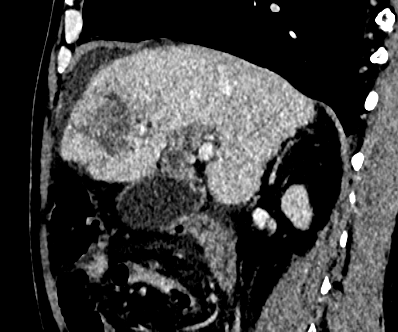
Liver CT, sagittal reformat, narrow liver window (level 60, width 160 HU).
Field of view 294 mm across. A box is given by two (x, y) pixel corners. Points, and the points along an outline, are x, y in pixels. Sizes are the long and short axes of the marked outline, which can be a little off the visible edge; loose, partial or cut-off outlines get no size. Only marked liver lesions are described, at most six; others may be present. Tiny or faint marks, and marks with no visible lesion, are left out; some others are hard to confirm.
Findings: There is a hypoattenuating lesion in the left liver lobe. It measures about 50 HU against about 85 HU in the liver around it. It may consist of adjoining lesions. It lies at (108, 128).
Impression: Hypoattenuating lesion in the left liver lobe on this plane.